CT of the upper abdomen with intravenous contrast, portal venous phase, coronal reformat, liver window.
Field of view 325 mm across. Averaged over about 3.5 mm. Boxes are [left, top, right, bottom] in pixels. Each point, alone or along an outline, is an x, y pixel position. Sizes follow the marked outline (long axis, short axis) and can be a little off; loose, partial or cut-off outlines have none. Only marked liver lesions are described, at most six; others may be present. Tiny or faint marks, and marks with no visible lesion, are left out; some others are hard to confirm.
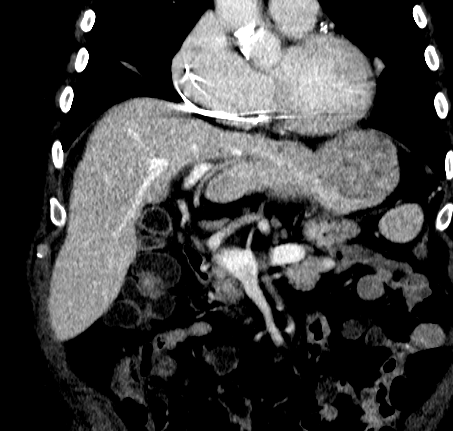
Description: Hypoattenuating mass in the left hepatic lobe, subcapsular, about 60 by 58 mm. It measures about 100 HU against about 120 HU in the liver around it. Location on the image: [321, 131, 399, 205].
Impression: Hypoattenuating mass in the left hepatic lobe, up to 6.0 cm here.